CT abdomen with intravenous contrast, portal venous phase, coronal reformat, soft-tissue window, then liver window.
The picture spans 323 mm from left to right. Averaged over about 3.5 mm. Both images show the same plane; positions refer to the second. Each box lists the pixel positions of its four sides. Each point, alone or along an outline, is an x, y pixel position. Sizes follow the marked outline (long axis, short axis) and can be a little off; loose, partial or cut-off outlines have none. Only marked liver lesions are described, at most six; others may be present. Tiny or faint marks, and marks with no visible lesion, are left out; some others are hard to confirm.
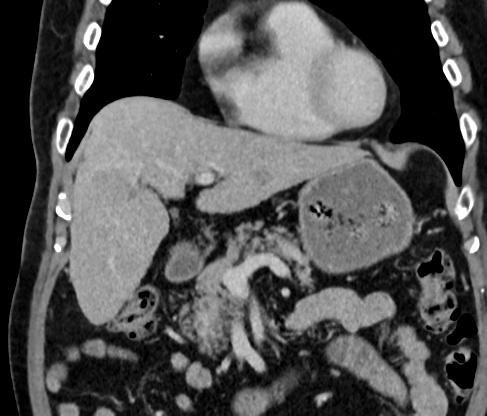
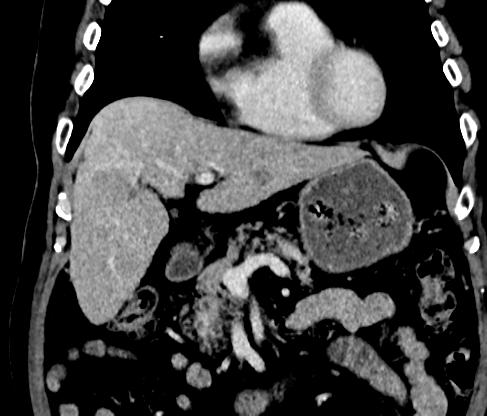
{"findings": "Two marked liver lesions are seen on this plane. (1) Mildly hypoattenuating mass lesion, in the right hepatic lobe, at (113, 185). (2) 1.3 x 1.1 cm rounded hypoattenuating lesion in the left hepatic lobe, within left=252, top=169, right=270, bottom=186.", "appearance": "Lesion 1 is hypoattenuating to the liver parenchyma by about 15 HU (85 versus 100 HU).", "impression": "Two liver lesions in both lobes on this plane."}